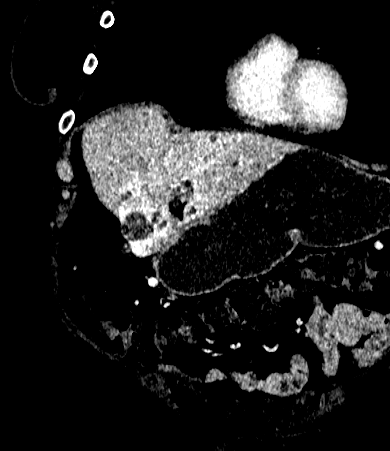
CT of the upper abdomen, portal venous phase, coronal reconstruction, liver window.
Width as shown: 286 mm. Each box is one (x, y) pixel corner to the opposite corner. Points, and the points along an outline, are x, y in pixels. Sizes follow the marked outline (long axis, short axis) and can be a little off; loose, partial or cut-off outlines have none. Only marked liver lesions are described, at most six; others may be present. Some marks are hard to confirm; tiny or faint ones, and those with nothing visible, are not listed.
A hypoattenuating mass lesion is seen mostly in the right hepatic lobe. Its attenuation is about 65 HU; the adjacent liver is about 135 HU. It enhances unevenly, from about 40 to 145 HU. Position: (138, 226).